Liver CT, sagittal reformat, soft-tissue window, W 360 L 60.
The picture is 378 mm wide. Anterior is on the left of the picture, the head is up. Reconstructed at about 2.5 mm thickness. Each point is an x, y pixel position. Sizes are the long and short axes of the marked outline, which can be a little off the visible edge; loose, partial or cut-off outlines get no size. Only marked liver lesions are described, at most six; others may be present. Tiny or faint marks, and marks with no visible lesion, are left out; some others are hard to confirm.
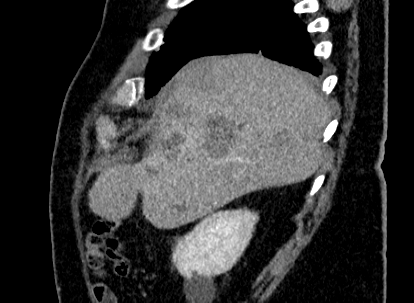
Description: There are at least five marked areas on this plane; they are parts of at least two liver lesions. (1a) 4.0 x 3.0 cm oval hypoattenuating part in the right hepatic lobe, at (219, 132). (1b) Hypoattenuating part, 2.7 x 1.5 cm, in the right hepatic lobe, at (176, 139). (1c) 2.1 x 1.7 cm hypoattenuating part in the right hepatic lobe, at (175, 111). (1d) 1.2 x 0.6 cm hypoattenuating part in the right hepatic lobe, at (151, 171). (2) Hypoattenuating lesion, in the right liver lobe, at (183, 208). Part 1a is hypoattenuating to the liver parenchyma by about 40 HU (45 versus 85 HU).
Summary: Multiple liver lesions in the right lobe, up to 4.0 cm here. All are hypoattenuating to the liver.